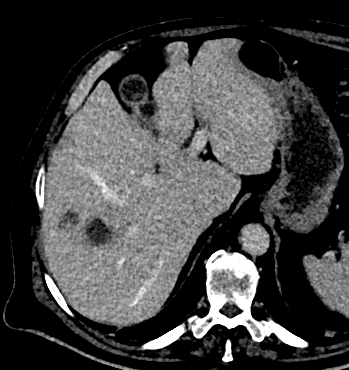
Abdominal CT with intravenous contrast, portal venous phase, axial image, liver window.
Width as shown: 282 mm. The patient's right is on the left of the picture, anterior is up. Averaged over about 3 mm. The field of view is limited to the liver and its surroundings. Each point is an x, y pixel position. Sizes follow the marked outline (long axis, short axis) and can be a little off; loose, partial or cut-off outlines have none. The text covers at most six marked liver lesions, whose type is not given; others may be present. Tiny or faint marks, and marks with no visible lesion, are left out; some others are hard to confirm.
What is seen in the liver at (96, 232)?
Poorly enhancing, hypoattenuating lesion in the right hepatic lobe. It is larger on the slices below. It measures about 35 HU against about 95 HU in the liver around it.
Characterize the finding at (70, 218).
Hypoattenuating, poorly enhancing lesion in the right liver lobe. It is larger on the slices below. It measures about 60 HU against about 100 HU in the liver around it.